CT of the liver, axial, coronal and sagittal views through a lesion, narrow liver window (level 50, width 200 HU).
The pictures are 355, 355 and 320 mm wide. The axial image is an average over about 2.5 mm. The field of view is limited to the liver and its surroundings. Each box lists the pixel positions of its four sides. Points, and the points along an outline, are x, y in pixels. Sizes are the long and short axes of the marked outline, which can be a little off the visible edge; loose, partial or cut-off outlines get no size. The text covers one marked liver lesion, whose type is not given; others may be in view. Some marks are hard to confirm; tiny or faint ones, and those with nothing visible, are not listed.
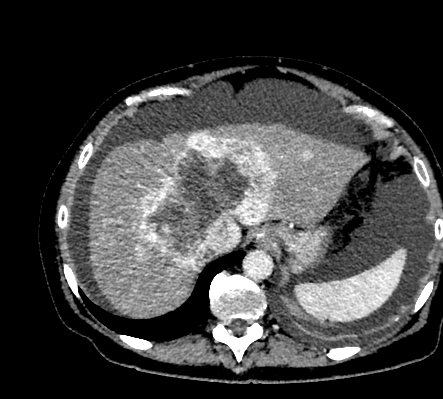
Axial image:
There is a large heterogeneous mass in the liver. Its attenuation is heterogeneous, from about 10 to 125 HU. Position: (218, 176).
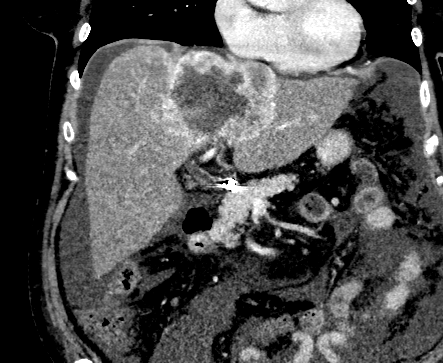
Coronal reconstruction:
It lies at (211, 98).
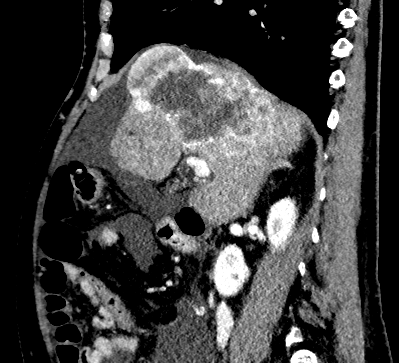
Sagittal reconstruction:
It lies at (200, 107).
Summary: Large heterogeneous mass in the liver.